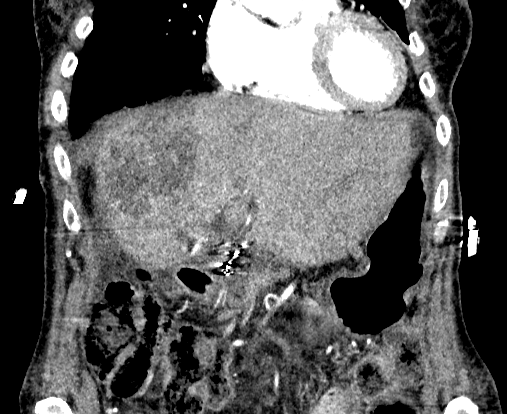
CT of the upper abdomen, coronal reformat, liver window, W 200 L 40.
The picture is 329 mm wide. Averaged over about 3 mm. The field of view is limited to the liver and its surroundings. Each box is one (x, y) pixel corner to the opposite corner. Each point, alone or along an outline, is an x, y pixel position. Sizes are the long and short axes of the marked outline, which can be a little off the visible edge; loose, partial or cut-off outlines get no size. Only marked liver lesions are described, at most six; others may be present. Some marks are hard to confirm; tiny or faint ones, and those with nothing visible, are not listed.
{"findings": "This plane shows a large lesion in the liver.", "position": "(159, 163).", "impression": "Large lesion in the liver on this plane."}